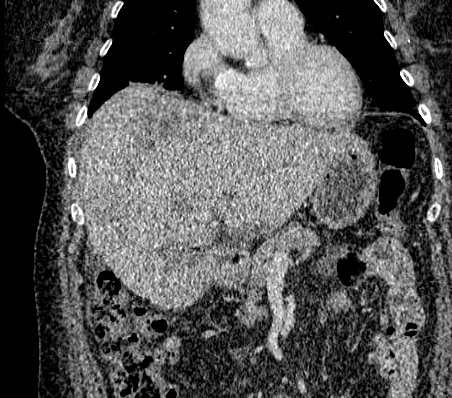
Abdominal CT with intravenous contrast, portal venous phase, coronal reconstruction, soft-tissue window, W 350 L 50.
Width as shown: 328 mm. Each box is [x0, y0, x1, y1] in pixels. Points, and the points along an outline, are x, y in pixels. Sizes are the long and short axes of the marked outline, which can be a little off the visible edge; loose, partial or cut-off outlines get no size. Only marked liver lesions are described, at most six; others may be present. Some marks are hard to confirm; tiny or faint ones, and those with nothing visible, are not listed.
Findings: This plane shows at least six marked areas, which belong to at least four liver lesions. (1) Hypoattenuating mass, 42 x 35 mm, in the liver, outline 153,99 167,100 168,102 174,103 177,107 178,112 183,118 183,121 177,133 173,137 167,139 162,145 156,146 152,149 143,150 137,148 135,144 135,139 132,134 132,118 136,107 140,103 144,102 145,100. (2a) Heterogeneously enhancing part, in the right liver lobe, at (112, 209). Only its margin lies in this plane. (3) Hypoattenuating lesion in the liver, at (172, 258). (4) 19 x 19 mm round poorly enhancing, hypoattenuating lesion in the liver, outline 177,194 182,194 185,197 190,198 194,202 195,210 188,218 177,219 172,215 171,205 173,198. (2b) Hypoattenuating part in the right liver lobe, at (118, 235). This plane passes near its edge. (2c) Hypoattenuating part in the right liver lobe, at (128, 174). Only its margin lies in this plane. Lesion 1 measures about 60 HU against about 85 HU in the liver around it. It is partially enhancing, ranging from about 15 to 100 HU.
Impression: Multiple liver lesions.